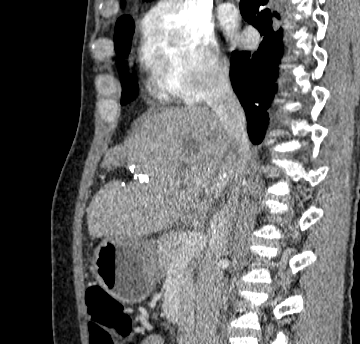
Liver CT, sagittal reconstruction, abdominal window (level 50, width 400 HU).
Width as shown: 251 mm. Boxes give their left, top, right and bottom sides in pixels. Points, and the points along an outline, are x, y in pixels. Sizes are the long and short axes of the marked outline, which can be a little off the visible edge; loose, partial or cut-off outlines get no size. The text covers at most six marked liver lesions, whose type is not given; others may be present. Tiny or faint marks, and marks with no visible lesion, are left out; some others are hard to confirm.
There are at least three marked areas on this plane; they are parts of at least two liver lesions. (1) Hypoattenuating lesion in the liver, at (191, 144). (2a) Hypoattenuating part, 8 x 6 mm, in the liver, outline (181, 162) (184, 162) (187, 165) (185, 171) (179, 171) (178, 166). (2b) Hypoattenuating part, in the liver, at (182, 186). Lesion 1's attenuation is about 40 HU; the adjacent liver is about 85 HU. It may consist of adjoining lesions.